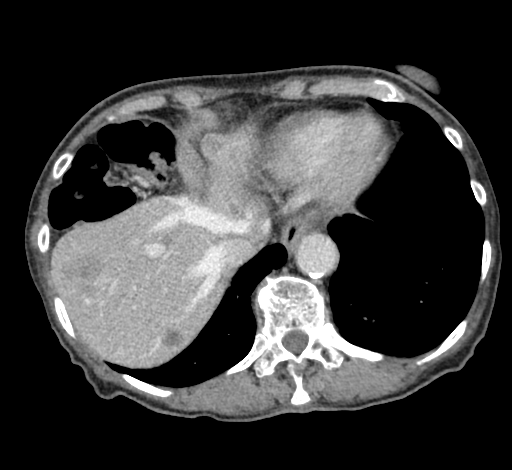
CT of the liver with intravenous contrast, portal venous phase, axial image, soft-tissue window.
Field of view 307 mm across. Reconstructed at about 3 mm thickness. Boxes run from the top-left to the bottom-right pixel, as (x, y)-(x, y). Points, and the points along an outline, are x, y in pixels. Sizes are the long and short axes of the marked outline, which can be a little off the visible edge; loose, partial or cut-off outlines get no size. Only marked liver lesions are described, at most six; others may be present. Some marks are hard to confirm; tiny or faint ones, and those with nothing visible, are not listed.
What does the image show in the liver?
Three marked liver lesions are seen on this slice. (1) 24 by 23 mm rounded hypoattenuating lesion in the right lobe, outline (82, 254) (94, 255) (101, 264) (101, 272) (94, 281) (92, 289) (89, 291) (83, 290) (76, 283) (66, 279) (63, 273) (64, 266) (76, 256). (2) Focal lesion in the liver, at (213, 146). This slice passes near its upper end. (3) 12 by 11 mm rounded poorly enhancing, hypoattenuating lesion in the right lobe, outline (168, 330) (176, 330) (181, 334) (182, 342) (180, 345) (167, 346) (163, 342) (163, 338).
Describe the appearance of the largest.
Lesion 1 is hypoattenuating to the liver parenchyma by about 25 HU (85 versus 110 HU).